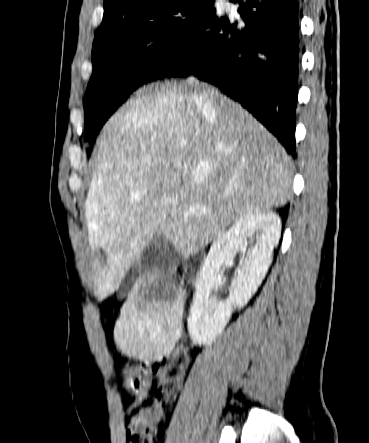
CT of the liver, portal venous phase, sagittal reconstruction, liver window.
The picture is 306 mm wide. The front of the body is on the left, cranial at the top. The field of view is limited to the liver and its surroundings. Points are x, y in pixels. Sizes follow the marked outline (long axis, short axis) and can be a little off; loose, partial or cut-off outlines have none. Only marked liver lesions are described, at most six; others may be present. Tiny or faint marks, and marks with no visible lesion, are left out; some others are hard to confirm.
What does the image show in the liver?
This plane shows at least two marked liver lesions. (1) Rounded hypoattenuating, poorly enhancing lesion, 37 by 31 mm, mainly in the right lobe, at (153, 293). (2) Hypoattenuating, poorly enhancing focal lesion, 18 by 11 mm, in the liver, at (101, 257).
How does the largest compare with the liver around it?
Lesion 1 is hypoattenuating to the liver parenchyma by about 35 HU (55 versus 90 HU).